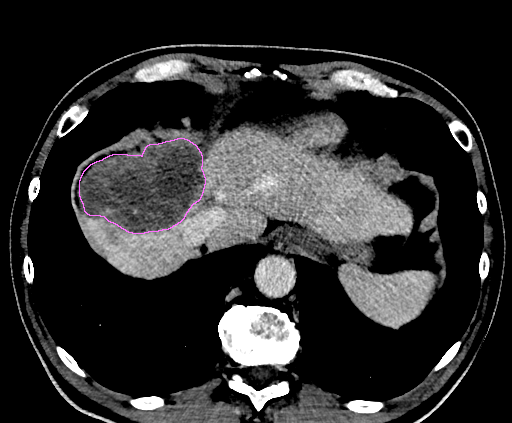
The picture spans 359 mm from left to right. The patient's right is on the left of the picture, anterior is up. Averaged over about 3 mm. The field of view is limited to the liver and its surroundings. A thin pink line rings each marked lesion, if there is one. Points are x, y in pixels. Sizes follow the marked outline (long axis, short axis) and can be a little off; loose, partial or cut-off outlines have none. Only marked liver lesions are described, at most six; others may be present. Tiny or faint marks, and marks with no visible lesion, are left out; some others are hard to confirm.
CT of the liver, portal venous phase, transverse slice, liver window, W 150 L 80.
Poorly enhancing, hypoattenuating mass mainly in the right lobe, about 9.0 x 6.0 cm. It is hypoattenuating to the liver parenchyma by about 40 HU (50 versus 90 HU).